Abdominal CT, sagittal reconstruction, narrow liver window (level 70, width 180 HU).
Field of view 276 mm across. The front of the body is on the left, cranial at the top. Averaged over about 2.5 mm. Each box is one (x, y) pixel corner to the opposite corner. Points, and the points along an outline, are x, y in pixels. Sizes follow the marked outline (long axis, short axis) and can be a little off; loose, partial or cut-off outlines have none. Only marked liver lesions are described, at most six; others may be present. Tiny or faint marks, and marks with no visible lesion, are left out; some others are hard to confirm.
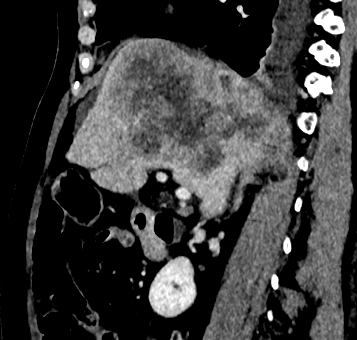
FINDINGS: A large lobulated hypoattenuating mass is seen in the liver. It measures about 50 HU against about 85 HU in the liver around it. It is heterogeneous, ranging from about 20 to 80 HU. It could be a cluster of lesions or two adjacent lesions that have merged. Location on the image: (156, 87).
Summary: Large lobulated hypoattenuating mass in the liver.